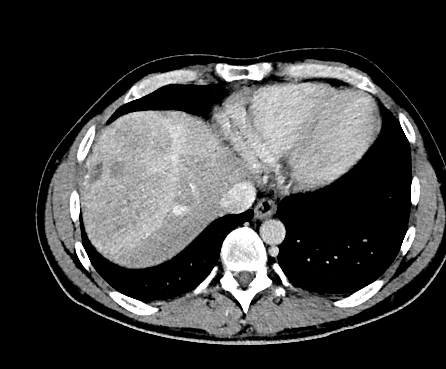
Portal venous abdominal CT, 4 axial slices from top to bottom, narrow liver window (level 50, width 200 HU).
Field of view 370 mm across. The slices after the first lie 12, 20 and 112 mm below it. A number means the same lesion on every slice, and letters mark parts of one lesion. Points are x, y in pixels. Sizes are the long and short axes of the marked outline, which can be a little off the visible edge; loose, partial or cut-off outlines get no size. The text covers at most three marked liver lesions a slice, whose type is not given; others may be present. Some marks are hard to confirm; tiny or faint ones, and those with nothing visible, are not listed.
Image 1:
(1) A nearly isoattenuating lesion is seen mainly in the right lobe; it measures about 112 x 74 mm on this slice.
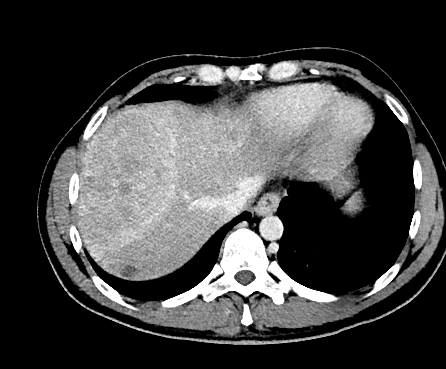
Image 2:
At least three marked liver lesions are seen on this slice. (1) Nearly isoattenuating lesion, 126 x 69 mm, mainly in the right lobe, at (124, 183). (2) 13 x 11 mm rounded hypoattenuating lesion in the right liver lobe, posteriorly, at (128, 271). (3) Hypoattenuating lesion in the left hepatic lobe, at (216, 113). It is larger on the slices below. Lesion 1's attenuation is about 85 HU; the adjacent liver is about 90 HU.
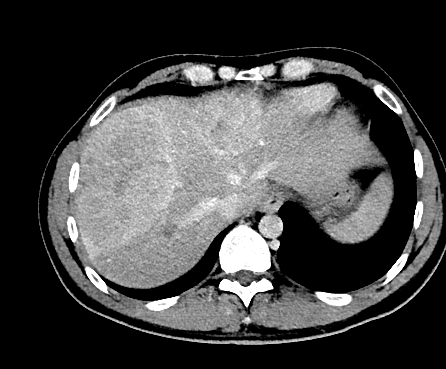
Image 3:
This slice shows at least two marked liver lesions. (1) 112 x 70 mm almost isoattenuating lesion mainly in the right lobe, at (127, 165). (4) Rounded hypoattenuating lesion, 13 x 11 mm, in the right hepatic lobe, at (168, 230).
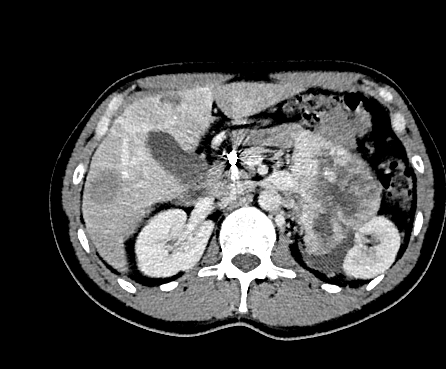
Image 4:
This slice shows two marked liver lesions. (5) Hypoattenuating lesion, 32 x 28 mm, in the right liver lobe, at (104, 184). (6) Oval hypoattenuating, poorly enhancing focal lesion, 17 x 11 mm, in the liver, at (174, 100). Lesion 5's attenuation is about 60 HU; the adjacent liver is about 85 HU.
IMPRESSION: Six marked liver lesions are seen on these slices in both lobes.